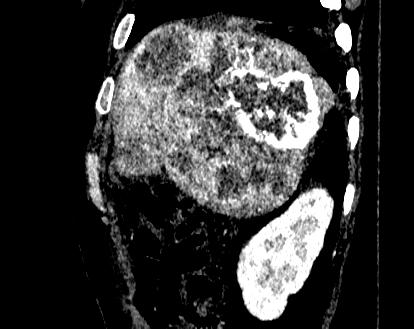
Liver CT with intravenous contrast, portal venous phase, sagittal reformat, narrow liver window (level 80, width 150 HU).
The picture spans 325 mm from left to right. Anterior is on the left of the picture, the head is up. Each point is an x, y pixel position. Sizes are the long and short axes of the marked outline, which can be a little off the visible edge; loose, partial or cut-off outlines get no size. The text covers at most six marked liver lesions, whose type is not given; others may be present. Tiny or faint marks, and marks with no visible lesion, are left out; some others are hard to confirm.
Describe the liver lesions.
A large lobulated heterogeneous mass is seen in the right lobe, abutting the liver capsule.
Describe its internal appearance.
Its outline is notched, as when neighboring lesions touch. It contains markedly hyperattenuating material (over 500 HU).
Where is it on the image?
Location on the image: (257, 120).